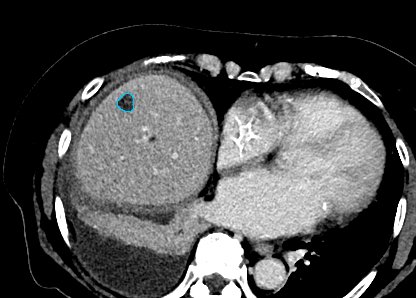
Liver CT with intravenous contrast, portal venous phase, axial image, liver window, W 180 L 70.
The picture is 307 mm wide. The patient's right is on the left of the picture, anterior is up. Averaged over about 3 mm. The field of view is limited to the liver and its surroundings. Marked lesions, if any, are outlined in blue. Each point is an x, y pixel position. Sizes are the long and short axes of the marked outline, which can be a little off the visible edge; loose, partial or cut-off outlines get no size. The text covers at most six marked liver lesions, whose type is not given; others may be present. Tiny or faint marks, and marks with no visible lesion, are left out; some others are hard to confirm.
Findings: A rounded hypoattenuating lesion is seen in the liver; it measures about 13 by 11 mm on this slice. It is hypoattenuating to the liver parenchyma by about 70 HU (15 versus 85 HU). It is well defined.
IMPRESSION: Rounded hypoattenuating lesion in the liver, up to 1.3 cm here.